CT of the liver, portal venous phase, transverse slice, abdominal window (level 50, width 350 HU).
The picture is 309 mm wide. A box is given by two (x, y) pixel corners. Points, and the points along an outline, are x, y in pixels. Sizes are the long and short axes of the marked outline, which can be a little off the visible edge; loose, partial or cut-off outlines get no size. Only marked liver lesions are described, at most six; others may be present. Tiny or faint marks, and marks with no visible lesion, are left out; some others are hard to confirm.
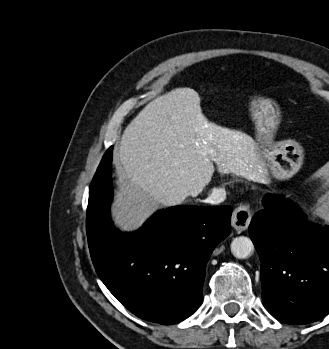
FINDINGS: No marked lesion here. Liver attenuation is about 105 HU.